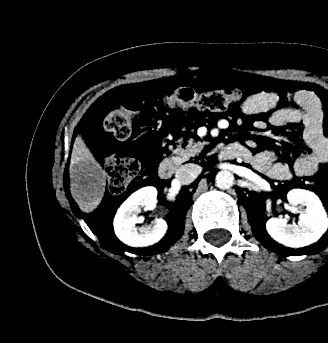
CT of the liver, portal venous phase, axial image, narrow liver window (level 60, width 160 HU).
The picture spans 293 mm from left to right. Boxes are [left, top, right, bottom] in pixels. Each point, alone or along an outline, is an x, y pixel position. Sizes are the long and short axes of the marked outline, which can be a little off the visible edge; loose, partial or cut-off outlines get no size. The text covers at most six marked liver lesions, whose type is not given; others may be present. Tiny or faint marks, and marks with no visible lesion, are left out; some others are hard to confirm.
This slice shows a lesion in the right lobe, about 39 by 30 mm. Location on the image: [71, 160, 104, 202].